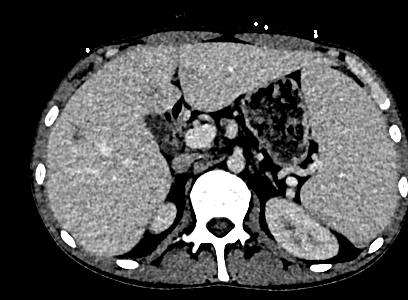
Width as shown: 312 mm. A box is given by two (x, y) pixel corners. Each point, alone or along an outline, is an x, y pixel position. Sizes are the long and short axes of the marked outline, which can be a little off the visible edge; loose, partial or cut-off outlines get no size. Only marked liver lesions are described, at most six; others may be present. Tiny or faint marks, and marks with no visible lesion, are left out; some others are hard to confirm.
Abdominal CT, axial image, narrow liver window (level 80, width 150 HU).
There is a hypoattenuating lesion in the right lobe, measuring about 13 x 11 mm. It measures about 75 HU against about 100 HU in the liver around it. Its bounding box is (69, 124)-(83, 140).